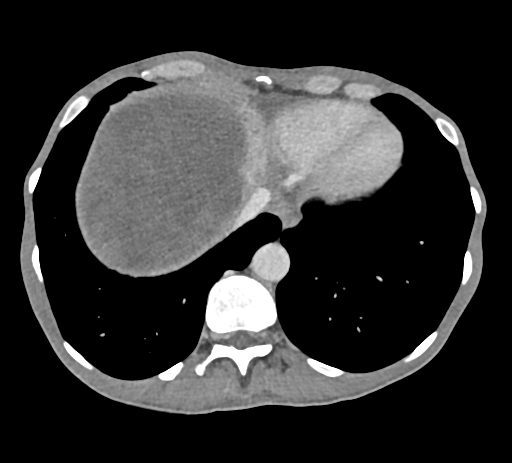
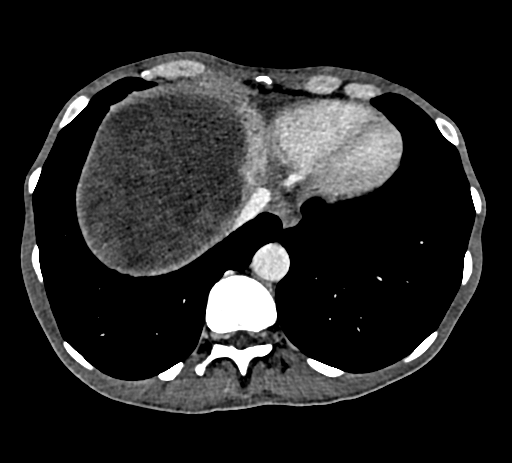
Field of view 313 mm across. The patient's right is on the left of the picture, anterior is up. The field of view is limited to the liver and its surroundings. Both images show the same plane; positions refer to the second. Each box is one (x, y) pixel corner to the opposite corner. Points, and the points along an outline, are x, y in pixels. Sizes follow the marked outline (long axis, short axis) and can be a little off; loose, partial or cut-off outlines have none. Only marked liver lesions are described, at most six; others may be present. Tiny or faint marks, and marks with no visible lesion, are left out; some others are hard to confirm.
Abdominal CT, portal venous phase, axial slice, soft-tissue window, then liver window.
- Findings: This slice shows a large hypoattenuating lesion in the liver, abutting the liver capsule.
- Appearance: It is hypoattenuating to the liver parenchyma by about 85 HU (35 versus 120 HU). It enhances only in part, measuring from about 20 to 75 HU.
- Position: (164, 179).
- Impression: Large hypoattenuating lesion in the liver on this slice.